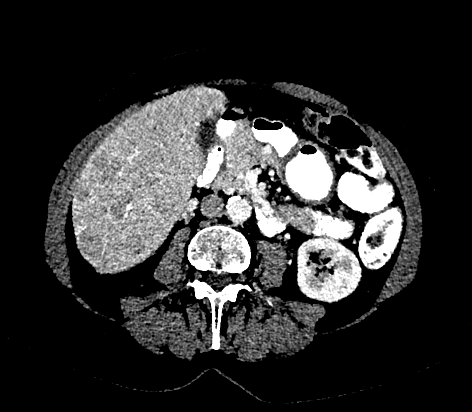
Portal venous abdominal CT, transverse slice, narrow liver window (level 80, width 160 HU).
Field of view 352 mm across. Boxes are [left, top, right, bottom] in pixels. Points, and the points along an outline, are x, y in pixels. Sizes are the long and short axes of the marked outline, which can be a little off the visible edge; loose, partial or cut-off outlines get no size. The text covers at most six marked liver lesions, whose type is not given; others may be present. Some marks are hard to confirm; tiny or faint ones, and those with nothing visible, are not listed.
{"findings": "This slice shows at least four marked liver lesions. (1) Heterogeneously enhancing lesion in the right liver lobe, at (93, 250). (2) Slightly hypoattenuating lesion, 2.2 x 1.8 cm, in the right lobe, within [91, 152, 119, 180]. (3) 1.7 x 1.0 cm hypoattenuating lesion in the right lobe, outline 126,198 128,198 129,200 124,205 123,215 121,217 117,217 113,214 112,208 122,203. (4) Rounded hypoattenuating focal lesion, in the right lobe, at (80, 193). It is larger on the slices above.", "impression": "Multiple liver lesions in the right lobe."}